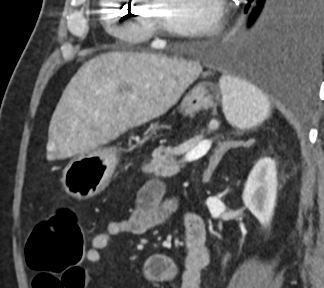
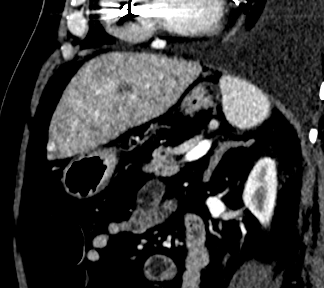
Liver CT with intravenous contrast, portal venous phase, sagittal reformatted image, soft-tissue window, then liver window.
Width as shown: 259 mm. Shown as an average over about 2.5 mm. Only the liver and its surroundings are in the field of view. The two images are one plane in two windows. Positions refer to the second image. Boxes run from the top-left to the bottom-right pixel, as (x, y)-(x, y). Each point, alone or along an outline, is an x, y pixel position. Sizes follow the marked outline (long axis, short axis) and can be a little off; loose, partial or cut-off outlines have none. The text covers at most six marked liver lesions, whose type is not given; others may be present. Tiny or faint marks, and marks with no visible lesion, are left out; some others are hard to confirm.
Description: There is a hyperattenuating lesion in the left hepatic lobe, measuring about 0.8 cm. It is too small to characterize. Its edge follows (47, 142) (53, 142) (55, 148) (53, 150) (47, 150) (48, 149).
Summary: Hyperattenuating lesion in the left hepatic lobe, 8 mm on this plane.